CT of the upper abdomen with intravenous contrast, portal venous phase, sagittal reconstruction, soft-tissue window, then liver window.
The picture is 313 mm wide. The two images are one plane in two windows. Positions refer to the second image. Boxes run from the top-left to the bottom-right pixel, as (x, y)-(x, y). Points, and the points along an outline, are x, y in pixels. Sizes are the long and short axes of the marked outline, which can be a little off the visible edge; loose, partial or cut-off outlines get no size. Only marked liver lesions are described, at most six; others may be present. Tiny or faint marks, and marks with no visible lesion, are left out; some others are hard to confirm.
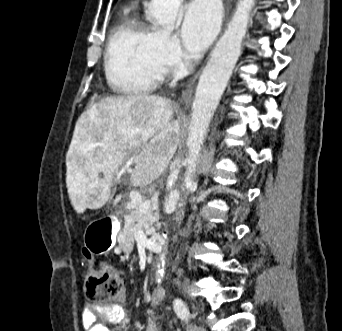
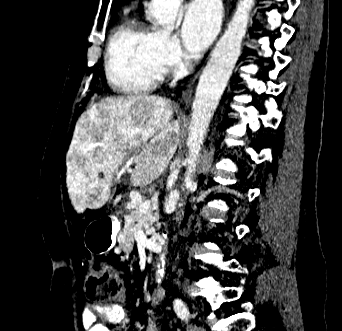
Findings: There are at least four marked areas on this plane; they are parts of at least three liver lesions. (1a) Large nearly isoattenuating part in the left hepatic lobe, at (89, 132). (2) Mildly hypoattenuating lesion mainly in the left lobe, at (160, 147). (1b) 1.4 x 1.2 cm rounded hypoattenuating part in the left hepatic lobe, within (90, 187)-(102, 201). (3) 0.7 cm hypoattenuating focal lesion in the left hepatic lobe, within (98, 172)-(103, 178). Lesion 3 is too small to characterize. Part 1a's attenuation is about 130 HU; the adjacent liver is about 135 HU. It may consist of adjoining lesions.
IMPRESSION: Multiple liver lesions in the left lobe.